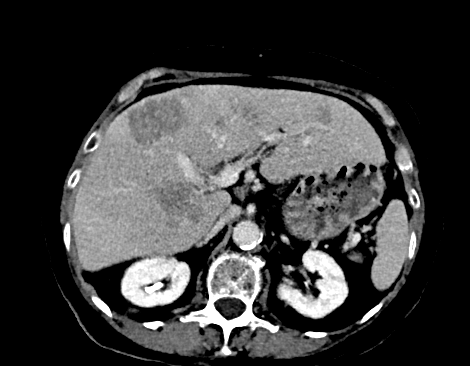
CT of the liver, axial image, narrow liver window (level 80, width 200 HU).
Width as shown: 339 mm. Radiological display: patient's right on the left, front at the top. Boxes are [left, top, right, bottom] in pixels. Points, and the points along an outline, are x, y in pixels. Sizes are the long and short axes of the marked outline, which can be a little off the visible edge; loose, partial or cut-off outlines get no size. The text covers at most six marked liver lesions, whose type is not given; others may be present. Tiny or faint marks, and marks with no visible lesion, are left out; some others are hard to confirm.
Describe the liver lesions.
This slice shows at least four marked areas, which belong to at least three liver lesions. (1a) Ovoid hypoattenuating part, in the liver, at (157, 117). This slice passes near its upper end. (1b) Lobulated hypoattenuating part in the liver, at (177, 199). It is larger on the slices below. (2) Hypoattenuating focal lesion, in the left lobe, at (324, 116). This slice passes near its lower end. (3) Hypoattenuating focal lesion, in the left hepatic lobe, at (247, 111). It is larger on the slices above.
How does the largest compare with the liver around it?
Part 1a measures about 80 HU against about 105 HU in the liver around it.